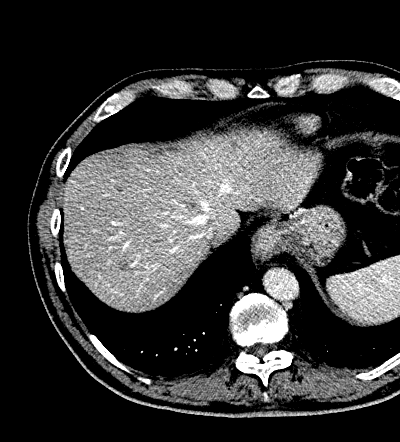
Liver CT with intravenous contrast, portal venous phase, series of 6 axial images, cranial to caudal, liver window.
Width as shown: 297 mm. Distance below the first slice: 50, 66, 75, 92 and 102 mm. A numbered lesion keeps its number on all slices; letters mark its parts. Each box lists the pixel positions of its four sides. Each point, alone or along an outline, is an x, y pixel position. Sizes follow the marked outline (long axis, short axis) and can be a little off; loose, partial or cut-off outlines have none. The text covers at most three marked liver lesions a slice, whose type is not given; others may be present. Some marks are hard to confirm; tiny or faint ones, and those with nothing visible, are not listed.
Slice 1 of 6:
(1) This slice shows a hypoattenuating lesion in the right liver lobe, about 0.6 cm. At this size it is too small to characterize. It lies within left=120, top=262, right=126, bottom=269.
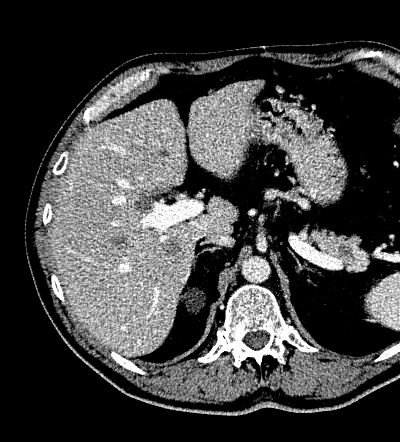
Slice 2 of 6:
This slice shows four marked areas, which belong to three liver lesions. (2) Hypoattenuating, poorly enhancing lesion, in the right lobe, at (144, 205). It is larger on the slices above. (3a) Hypoattenuating, poorly enhancing part in the right liver lobe, at (171, 247). This slice passes near its upper end. (3b) Oval hypoattenuating part, in the right hepatic lobe, at (119, 240). This slice passes near its upper end. Lesion 2 measures about 45 HU against about 85 HU in the liver around it.
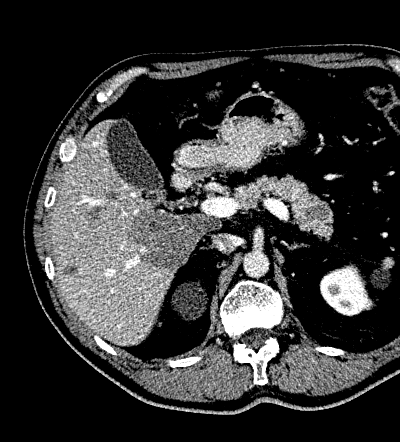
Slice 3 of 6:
This slice shows three marked liver lesions. (3) Poorly enhancing, hypoattenuating mass, mostly in the right hepatic lobe, subcapsular, at (167, 241). (4) Ovoid hypoattenuating, poorly enhancing focal lesion, in the right hepatic lobe, at (94, 214). This slice passes near its upper end. (5) Hypoattenuating lesion, 1.0 x 0.7 cm, in the right liver lobe, within left=65, top=266, right=77, bottom=275. Lesion 3 is hypoattenuating to the liver parenchyma by about 35 HU (50 versus 85 HU).
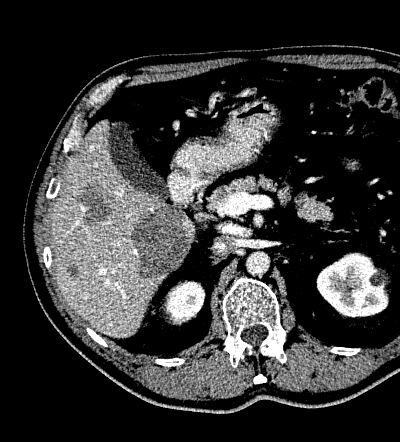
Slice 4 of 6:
This slice shows three marked liver lesions. (3) Hypoattenuating, poorly enhancing mass, 5.5 x 4.3 cm, mostly in the right hepatic lobe, subcapsular, within left=131, top=207, right=190, bottom=277. (4) 3.1 x 2.6 cm hypoattenuating, poorly enhancing lesion in the right hepatic lobe, within left=78, top=183, right=112, bottom=224. (5) 0.9 x 0.7 cm hypoattenuating lesion in the right hepatic lobe, within left=68, top=266, right=78, bottom=276. Lesion 3 is hypoattenuating to the liver parenchyma by about 35 HU (50 versus 85 HU).
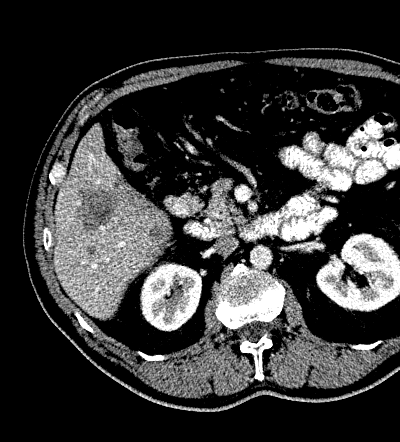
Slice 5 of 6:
Three focal liver lesions are marked on this slice. (4) 3.6 x 3.3 cm round hypoattenuating, poorly enhancing lesion in the right lobe, within left=76, top=185, right=120, bottom=230. (3) Hypoattenuating focal lesion in the right liver lobe, abutting the liver capsule, at (159, 234). It is larger on the slices above. (6) Hypoattenuating lesion, 0.5 cm, in the right lobe, within left=88, top=248, right=94, bottom=253. Lesion 6 is too small to characterize. Lesion 4's attenuation is about 50 HU; the adjacent liver is about 85 HU.
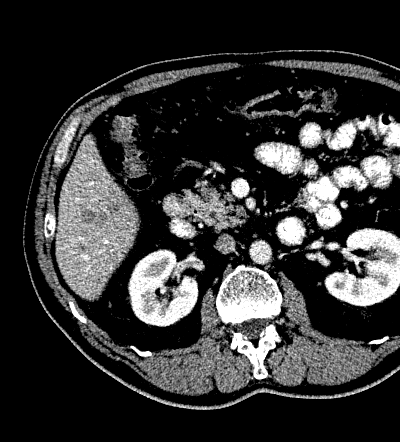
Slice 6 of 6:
One marked liver lesion appears as at least two separate parts on this slice. (4a) Oval hypoattenuating, poorly enhancing part, in the right lobe, at (88, 216). This slice passes near its lower end. (4b) Hypoattenuating part, in the right liver lobe, at (112, 207). It is larger on the slices above. Part 4a measures about 55 HU against about 85 HU in the liver around it.
Conclusion: These slices show seven marked liver lesions.